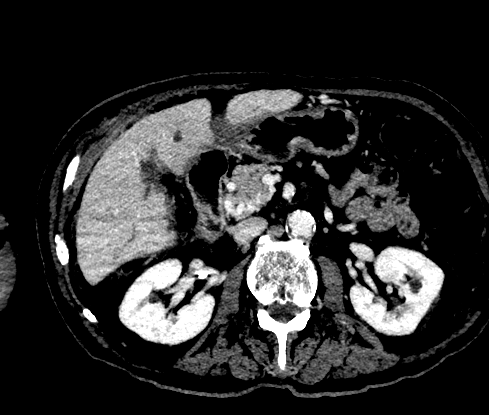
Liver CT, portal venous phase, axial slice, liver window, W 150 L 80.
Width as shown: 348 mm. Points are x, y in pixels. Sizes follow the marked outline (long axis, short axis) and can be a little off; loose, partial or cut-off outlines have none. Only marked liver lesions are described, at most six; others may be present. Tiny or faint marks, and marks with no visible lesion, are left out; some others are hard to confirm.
- Findings: This slice shows a hypoattenuating lesion in the liver.
- Position: It lies at (177, 137).
- Impression: Hypoattenuating lesion in the liver on this slice.